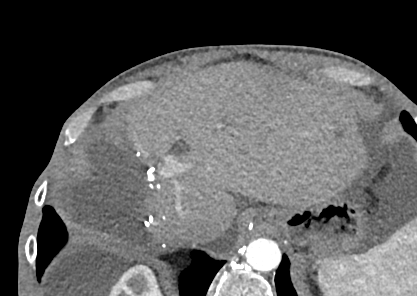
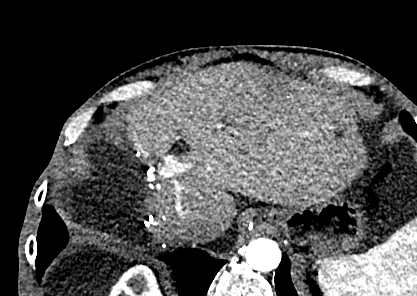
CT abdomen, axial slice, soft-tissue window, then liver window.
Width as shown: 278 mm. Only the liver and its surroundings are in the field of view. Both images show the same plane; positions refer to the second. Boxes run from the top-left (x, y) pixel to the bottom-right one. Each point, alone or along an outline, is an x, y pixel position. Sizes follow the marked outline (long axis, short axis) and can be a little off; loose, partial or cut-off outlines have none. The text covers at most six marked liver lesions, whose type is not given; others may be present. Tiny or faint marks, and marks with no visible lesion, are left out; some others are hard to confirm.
FINDINGS: Two focal liver lesions are marked on this slice. (1) 13 x 11 mm round hypoattenuating lesion in the liver, within (171, 139) to (189, 154). (2) Hypoattenuating focal lesion in the liver, at (339, 132). It is larger on the slices below. Lesion 1's attenuation is about 15 HU; the adjacent liver is about 75 HU. It is well defined.
Conclusion: Multiple liver lesions, up to 1.3 cm here.